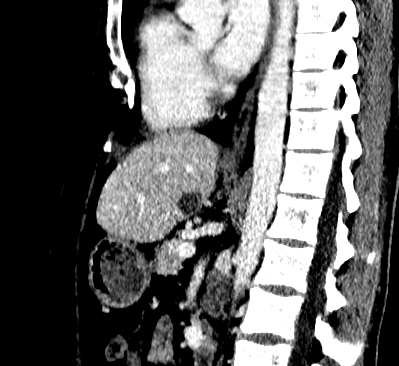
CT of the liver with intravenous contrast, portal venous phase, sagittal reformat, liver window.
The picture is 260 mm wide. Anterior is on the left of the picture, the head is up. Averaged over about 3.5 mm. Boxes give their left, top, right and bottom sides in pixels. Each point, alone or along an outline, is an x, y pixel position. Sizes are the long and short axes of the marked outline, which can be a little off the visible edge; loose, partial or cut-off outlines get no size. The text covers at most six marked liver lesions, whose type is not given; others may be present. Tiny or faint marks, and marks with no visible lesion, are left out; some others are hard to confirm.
FINDINGS: There is a round hypoattenuating lesion in the liver, measuring about 17 by 15 mm. It is hypoattenuating to the liver parenchyma by about 65 HU (40 versus 105 HU). It is well defined. Its bounding box is left=177, top=192, right=201, bottom=214.
IMPRESSION: Round hypoattenuating lesion, 1.7 cm, in the liver.